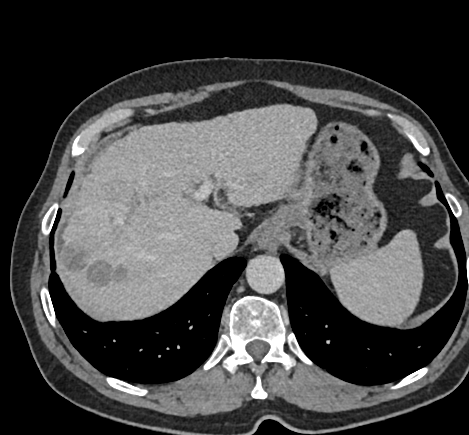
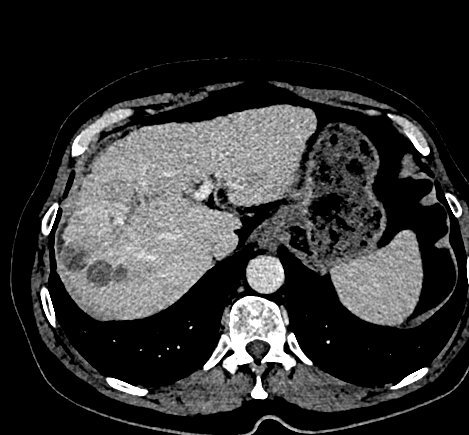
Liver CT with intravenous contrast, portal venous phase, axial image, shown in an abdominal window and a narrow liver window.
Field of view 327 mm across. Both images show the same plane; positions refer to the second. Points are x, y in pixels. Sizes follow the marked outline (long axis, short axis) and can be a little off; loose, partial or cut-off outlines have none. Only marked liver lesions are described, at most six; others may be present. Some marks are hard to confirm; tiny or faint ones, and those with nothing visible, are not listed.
FINDINGS: This slice shows at least three marked liver lesions. (1) Lobulated hypoattenuating, poorly enhancing mass lesion in the right hepatic lobe, 49 by 19 mm overall, at (76, 257). (2) 20 by 17 mm rounded mildly hypoattenuating lesion in the right hepatic lobe, at (117, 190). (3) Slightly hypoattenuating lesion in the left liver lobe, at (253, 179). Lesion 1 measures about 45 HU against about 90 HU in the liver around it. Its outline is notched, as when neighboring lesions touch.
Impression: Multiple liver lesions in both lobes, up to 4.9 cm here. All are hypoattenuating to the liver.